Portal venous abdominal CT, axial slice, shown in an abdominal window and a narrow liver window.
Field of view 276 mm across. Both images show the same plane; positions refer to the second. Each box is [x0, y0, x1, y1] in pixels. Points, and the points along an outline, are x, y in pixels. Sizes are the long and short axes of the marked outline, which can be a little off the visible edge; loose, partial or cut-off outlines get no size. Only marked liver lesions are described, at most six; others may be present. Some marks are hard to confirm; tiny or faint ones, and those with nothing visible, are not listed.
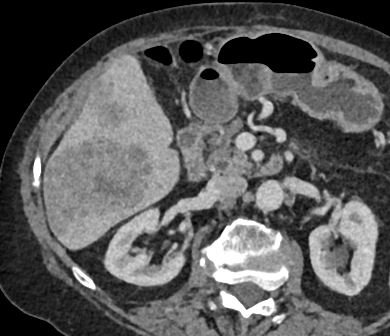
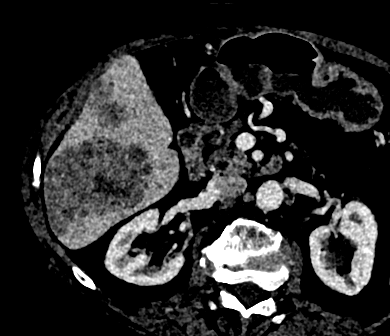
Findings: One marked liver lesion appears as two separate parts on this slice. (1a) Hypoattenuating part, 8.6 x 5.9 cm, in the right liver lobe, within [45, 138, 152, 234]. (1b) Hypoattenuating part, in the right hepatic lobe, toward the front, at (111, 114). Part 1a measures about 65 HU against about 105 HU in the liver around it.